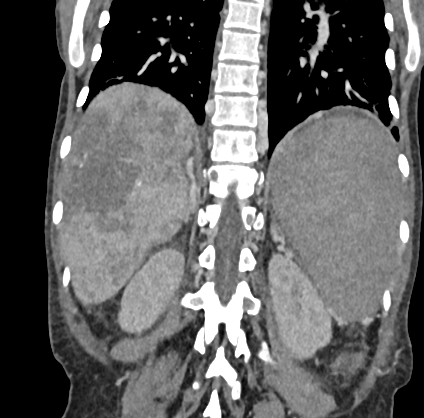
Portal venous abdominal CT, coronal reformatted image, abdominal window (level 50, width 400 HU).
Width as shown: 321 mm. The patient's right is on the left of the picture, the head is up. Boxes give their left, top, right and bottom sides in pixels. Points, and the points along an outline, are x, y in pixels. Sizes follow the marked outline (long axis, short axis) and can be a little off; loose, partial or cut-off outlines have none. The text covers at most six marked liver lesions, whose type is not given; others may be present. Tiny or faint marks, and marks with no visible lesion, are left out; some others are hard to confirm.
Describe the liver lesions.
This plane shows two marked liver lesions. (1) Large hypoattenuating mass in the right liver lobe, at (113, 149). (2) Hypoattenuating lesion in the right hepatic lobe, at (124, 266).
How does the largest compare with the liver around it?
Lesion 1's attenuation is about 55 HU; the adjacent liver is about 95 HU. It is partially enhancing, ranging from about 30 to 90 HU. Its outline is notched, as when neighboring lesions touch.